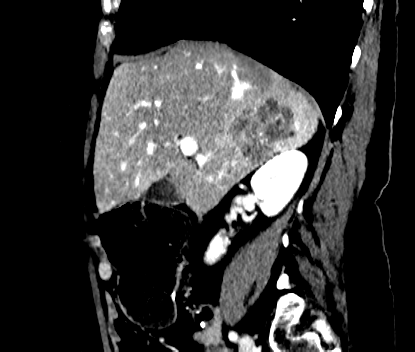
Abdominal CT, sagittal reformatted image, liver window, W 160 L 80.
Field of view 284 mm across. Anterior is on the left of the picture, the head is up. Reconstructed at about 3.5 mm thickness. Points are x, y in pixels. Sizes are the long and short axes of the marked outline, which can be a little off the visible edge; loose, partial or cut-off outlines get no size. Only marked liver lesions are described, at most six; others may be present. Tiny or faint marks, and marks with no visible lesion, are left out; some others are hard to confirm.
- Findings: This plane shows a hypoattenuating mass lesion in the right hepatic lobe, toward the back, about 45 x 33 mm.
- Appearance: It measures about 75 HU against about 105 HU in the liver around it. It is heterogeneous, ranging from about 50 to 105 HU.
- Impression: Hypoattenuating mass lesion in the right hepatic lobe, 4.5 cm on this plane.